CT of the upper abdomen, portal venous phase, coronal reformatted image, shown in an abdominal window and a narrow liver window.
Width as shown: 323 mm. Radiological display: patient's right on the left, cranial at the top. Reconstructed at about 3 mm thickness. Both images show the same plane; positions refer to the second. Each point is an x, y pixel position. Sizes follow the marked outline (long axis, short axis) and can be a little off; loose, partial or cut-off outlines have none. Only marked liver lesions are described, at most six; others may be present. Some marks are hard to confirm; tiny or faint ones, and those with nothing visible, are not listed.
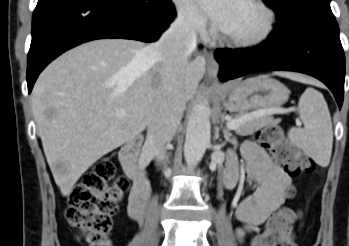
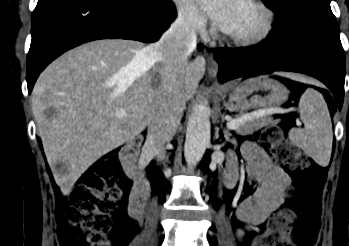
- Findings: This plane shows at least three marked liver lesions. (1) Ovoid hypoattenuating lesion, 21 x 11 mm, in the liver, at (155, 75). (2) Round hypoattenuating lesion, 17 x 14 mm, in the right lobe, at (61, 168). (3) 13 x 12 mm round hypoattenuating focal lesion in the right hepatic lobe, at (50, 112).
- Appearance: Lesion 1 is hypoattenuating to the liver parenchyma by about 30 HU (80 versus 110 HU).
- Impression: Multiple liver lesions, up to 2.1 cm here. All are hypoattenuating to the liver.